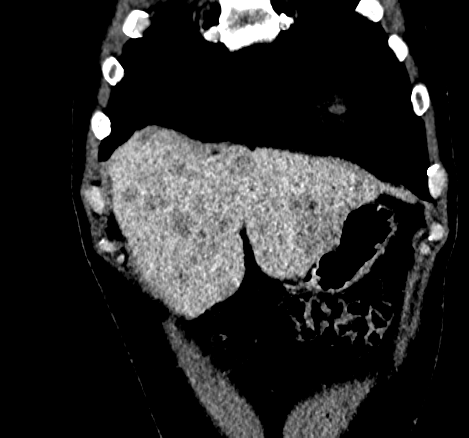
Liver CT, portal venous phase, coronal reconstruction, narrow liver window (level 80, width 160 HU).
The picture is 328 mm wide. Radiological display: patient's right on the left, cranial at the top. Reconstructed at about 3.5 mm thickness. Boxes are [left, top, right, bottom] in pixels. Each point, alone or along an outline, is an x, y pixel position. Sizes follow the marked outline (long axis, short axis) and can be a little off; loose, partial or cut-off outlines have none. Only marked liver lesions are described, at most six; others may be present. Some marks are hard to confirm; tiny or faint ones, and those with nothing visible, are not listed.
Description: This plane shows at least six marked liver lesions. (1) Faintly hypoattenuating mass in the left lobe, at (205, 244). (2) 18 by 13 mm oval faintly hypoattenuating focal lesion in the left hepatic lobe, within [228, 152, 251, 173]. (3) 11 by 9 mm hypoattenuating lesion in the left lobe, within [171, 162, 184, 173]. (4) Hypoattenuating focal lesion, in the liver, at (130, 196). (5) 6 mm hypoattenuating lesion in the left liver lobe, within [308, 202, 315, 209]. (6) Hypoattenuating lesion in the left lobe, at (261, 229). Only its margin lies in this plane. Lesion 5 is too small to characterize. Lesion 1's attenuation is about 90 HU; the adjacent liver is about 100 HU. It may consist of adjoining lesions.
Conclusion: Multiple liver lesions. All are hypoattenuating to the liver.